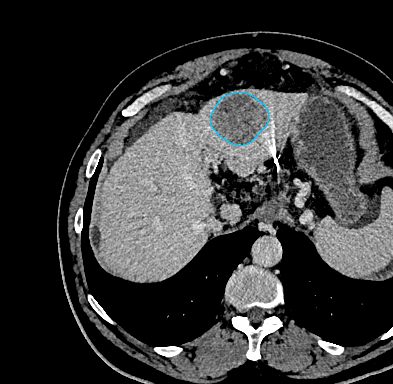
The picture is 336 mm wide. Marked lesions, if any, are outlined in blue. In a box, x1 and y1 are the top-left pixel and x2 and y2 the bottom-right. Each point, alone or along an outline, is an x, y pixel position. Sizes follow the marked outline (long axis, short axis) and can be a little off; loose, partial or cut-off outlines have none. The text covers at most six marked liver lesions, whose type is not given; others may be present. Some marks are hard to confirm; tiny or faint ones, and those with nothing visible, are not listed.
Portal venous liver CT, axial slice, narrow liver window (level 60, width 200 HU).
- Findings: There is a round poorly enhancing, hypoattenuating mass lesion in the left lobe, measuring about 5.0 x 4.4 cm.
- Appearance: Its attenuation is about 45 HU; the adjacent liver is about 85 HU.
- Impression: Round poorly enhancing, hypoattenuating mass lesion in the left lobe, up to 5.0 cm here.